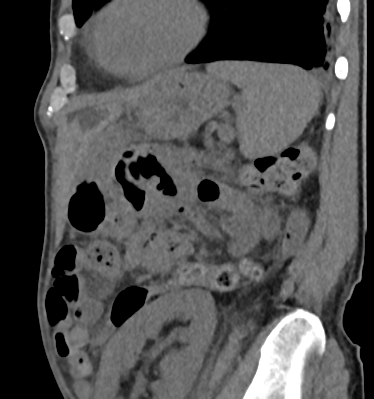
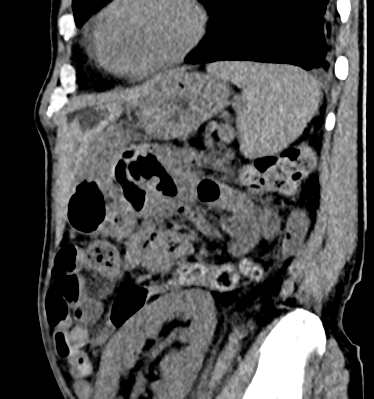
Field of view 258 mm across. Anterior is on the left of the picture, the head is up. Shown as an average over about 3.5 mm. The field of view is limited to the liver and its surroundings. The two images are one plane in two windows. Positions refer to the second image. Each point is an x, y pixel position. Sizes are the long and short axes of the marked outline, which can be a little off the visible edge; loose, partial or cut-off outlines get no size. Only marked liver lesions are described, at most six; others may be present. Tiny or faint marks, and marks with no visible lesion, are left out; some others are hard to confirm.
Abdominal CT, sagittal reformatted image, soft-tissue window, then liver window.
- Findings: An oval hypoattenuating lesion is seen in the left lobe; it measures about 22 by 16 mm on this plane.
- Appearance: Its attenuation is about 10 HU; the adjacent liver is about 50 HU.
- Impression: Oval hypoattenuating lesion in the left lobe, up to 2.2 cm here.